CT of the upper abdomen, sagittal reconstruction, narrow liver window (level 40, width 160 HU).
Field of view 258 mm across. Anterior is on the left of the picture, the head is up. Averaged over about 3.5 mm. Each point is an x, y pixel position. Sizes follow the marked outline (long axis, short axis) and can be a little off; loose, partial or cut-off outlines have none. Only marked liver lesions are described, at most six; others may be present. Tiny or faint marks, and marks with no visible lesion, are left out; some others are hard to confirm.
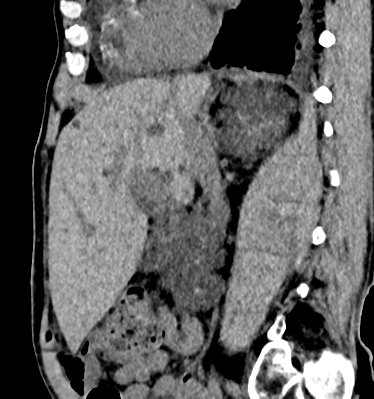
On this image: At least three marked liver lesions are seen on this plane. (1) Slightly hypoattenuating mass lesion, in the liver, at (146, 188). (2) Oval hypoattenuating focal lesion, in the liver, at (156, 128). This plane passes near its edge. (3) Hypoattenuating focal lesion in the left lobe, at (112, 173). Lesion 1 measures about 35 HU against about 50 HU in the liver around it.
Conclusion: Multiple liver lesions. All are hypoattenuating to the liver.